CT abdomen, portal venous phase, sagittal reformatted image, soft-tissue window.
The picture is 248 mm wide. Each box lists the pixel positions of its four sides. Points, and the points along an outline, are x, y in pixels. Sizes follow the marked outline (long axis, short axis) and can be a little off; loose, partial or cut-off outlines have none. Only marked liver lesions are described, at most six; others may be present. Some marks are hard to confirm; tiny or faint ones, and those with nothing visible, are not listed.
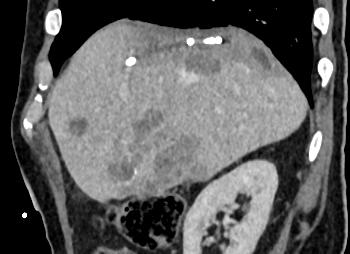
On this image: Three marked liver lesions are seen on this plane. (1) Lobulated hypoattenuating lesion, 72 x 63 mm overall, mainly in the right lobe, abutting the liver capsule, outline (150, 107) (160, 111) (164, 125) (175, 133) (196, 138) (199, 142) (197, 158) (207, 169) (208, 175) (203, 180) (176, 182) (158, 194) (121, 195) (119, 186) (109, 177) (108, 166) (117, 156) (118, 147) (132, 121) (140, 118). (2) Large hypoattenuating mass lesion mainly in the right lobe, abutting the liver capsule, at (157, 46). (3) 16 x 14 mm rounded hypoattenuating lesion in the liver, outline (75, 117) (84, 117) (88, 123) (86, 132) (81, 136) (74, 136) (68, 129) (69, 121). Lesion 1's attenuation is about 75 HU; the adjacent liver is about 105 HU. It shows heterogeneous contrast enhancement, from about 45 to 110 HU. Its outline is notched, as when neighboring lesions touch.
Conclusion: Three liver lesions on this plane. All are hypoattenuating to the liver.